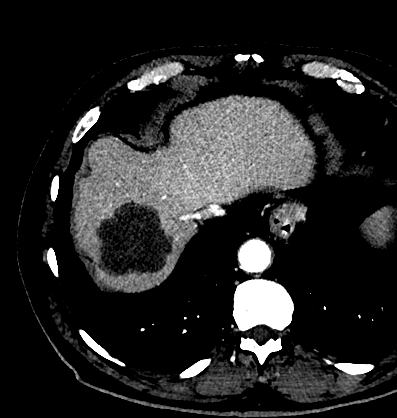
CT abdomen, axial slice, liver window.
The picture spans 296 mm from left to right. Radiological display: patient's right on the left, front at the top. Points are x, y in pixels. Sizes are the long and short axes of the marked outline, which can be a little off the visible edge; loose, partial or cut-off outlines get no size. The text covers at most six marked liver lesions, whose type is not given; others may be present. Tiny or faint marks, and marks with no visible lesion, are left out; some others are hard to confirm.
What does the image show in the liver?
There is a round hypoattenuating mass in the right lobe, measuring about 60 x 56 mm.
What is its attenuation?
It is hypoattenuating to the liver parenchyma by about 65 HU (25 versus 90 HU). It is well circumscribed.